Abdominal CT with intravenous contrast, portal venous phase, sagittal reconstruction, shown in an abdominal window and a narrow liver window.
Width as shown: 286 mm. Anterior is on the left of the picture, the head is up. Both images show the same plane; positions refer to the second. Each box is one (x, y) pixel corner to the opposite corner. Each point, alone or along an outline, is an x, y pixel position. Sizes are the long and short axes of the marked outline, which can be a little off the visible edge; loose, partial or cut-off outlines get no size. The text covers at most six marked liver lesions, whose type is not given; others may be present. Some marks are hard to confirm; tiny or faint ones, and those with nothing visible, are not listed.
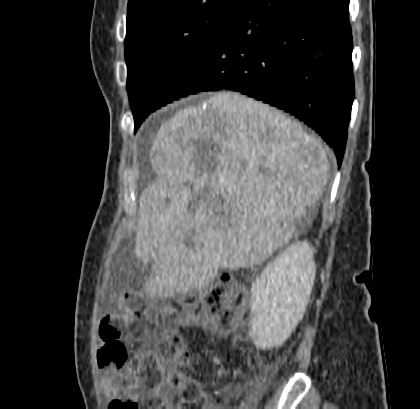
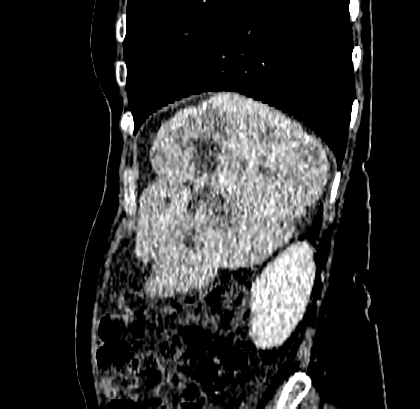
On this image: Two focal liver lesions are marked on this plane. (1) Large hypoattenuating mass lesion, in the right hepatic lobe, at (196, 147). (2) 0.8 x 0.6 cm hypoattenuating lesion in the right hepatic lobe, outline 260,165 264,165 265,168 268,168 268,173 260,173. Lesion 1 is hypoattenuating to the liver parenchyma by about 25 HU (75 versus 100 HU). It enhances only in part, measuring from about 35 to 105 HU. Its outline is notched, as when neighboring lesions touch.
Summary: Multiple liver lesions in the right lobe.